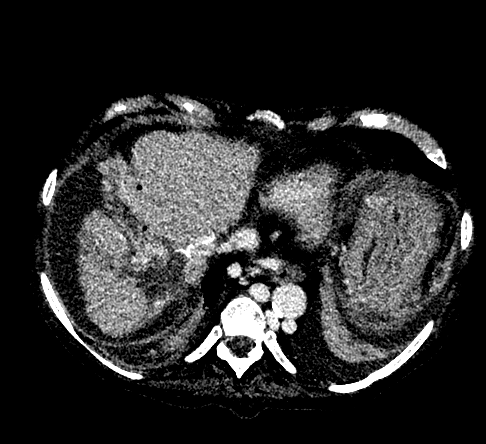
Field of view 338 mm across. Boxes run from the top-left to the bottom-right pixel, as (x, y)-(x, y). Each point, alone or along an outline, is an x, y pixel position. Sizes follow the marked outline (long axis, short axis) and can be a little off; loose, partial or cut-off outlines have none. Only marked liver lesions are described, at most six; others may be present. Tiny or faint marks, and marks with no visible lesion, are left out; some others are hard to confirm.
CT abdomen with intravenous contrast, portal venous phase, axial image, narrow liver window (level 90, width 150 HU).
Findings: There is a poorly enhancing, hypoattenuating mass lesion mostly in the right hepatic lobe, measuring about 39 by 27 mm. Its attenuation is about 50 HU; the adjacent liver is about 100 HU. Location on the image: (134, 253)-(185, 299).
Summary: Poorly enhancing, hypoattenuating mass lesion mostly in the right hepatic lobe, up to 3.9 cm here.